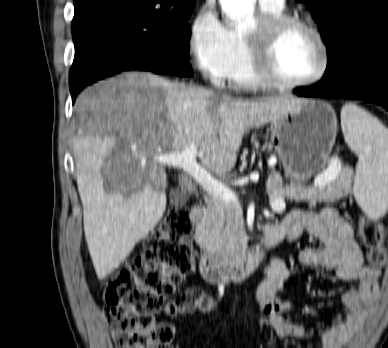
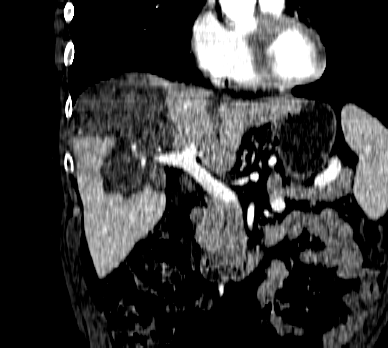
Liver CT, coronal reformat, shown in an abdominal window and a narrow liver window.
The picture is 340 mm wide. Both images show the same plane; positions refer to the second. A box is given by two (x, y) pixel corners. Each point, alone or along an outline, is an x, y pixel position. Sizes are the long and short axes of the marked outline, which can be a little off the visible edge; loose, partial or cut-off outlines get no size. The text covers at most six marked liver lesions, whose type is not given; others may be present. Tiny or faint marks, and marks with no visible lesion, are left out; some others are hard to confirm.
FINDINGS: This plane shows three marked areas, which belong to two liver lesions. (1a) Large hypoattenuating part mainly in the right lobe, at (145, 122). (1b) 22 by 12 mm hypoattenuating part in the liver, within (206, 94)-(221, 116). (2) Hypoattenuating focal lesion, in the right liver lobe, at (157, 183). Part 1a measures about 65 HU against about 125 HU in the liver around it. It could be a cluster of lesions or two adjacent lesions that have merged. It is well defined.
IMPRESSION: Multiple liver lesions. All are hypoattenuating to the liver.